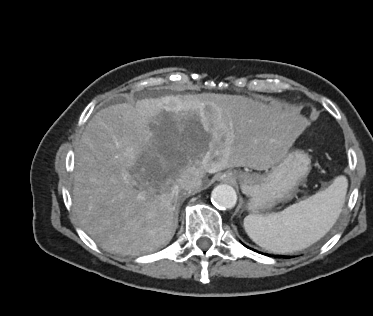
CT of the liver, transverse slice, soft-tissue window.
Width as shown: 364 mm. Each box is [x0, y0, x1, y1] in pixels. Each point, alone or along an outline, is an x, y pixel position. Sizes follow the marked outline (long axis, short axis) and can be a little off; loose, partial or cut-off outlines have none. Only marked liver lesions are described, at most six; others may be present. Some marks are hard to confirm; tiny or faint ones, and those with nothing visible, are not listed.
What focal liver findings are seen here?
A heterogeneous lesion is seen in the liver; it measures about 110 x 89 mm overall on this slice.
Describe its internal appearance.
It is heterogeneous, ranging from about 25 to 115 HU. It may consist of adjoining lesions.
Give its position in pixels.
Position: [128, 99, 227, 199].